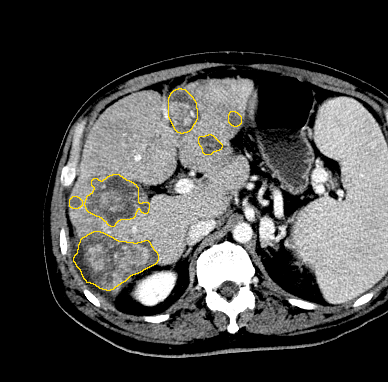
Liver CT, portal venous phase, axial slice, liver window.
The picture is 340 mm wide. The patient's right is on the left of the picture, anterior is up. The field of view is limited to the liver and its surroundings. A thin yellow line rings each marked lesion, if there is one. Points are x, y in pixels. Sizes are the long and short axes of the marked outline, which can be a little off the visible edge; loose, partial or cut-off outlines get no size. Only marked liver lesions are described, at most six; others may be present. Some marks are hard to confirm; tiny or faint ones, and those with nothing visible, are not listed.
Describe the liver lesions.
This slice shows six marked areas, which belong to two liver lesions. (1a) Hypoattenuating part, 7.4 x 4.9 cm, in the right hepatic lobe, at (103, 261). (1b) Hypoattenuating, poorly enhancing part in the right hepatic lobe, 5.6 x 4.5 cm overall, at (115, 198). (1c) Ovoid slightly hypoattenuating part, 3.8 x 2.5 cm, mostly in the left hepatic lobe, at (182, 108). (2) 2.1 x 1.6 cm poorly enhancing, hypoattenuating lesion in the left lobe, at (209, 144). (1d) 1.3 x 1.1 cm round hypoattenuating, poorly enhancing part in the left hepatic lobe, at (234, 118). (1e) 1.1 x 1.0 cm round hypoattenuating, poorly enhancing part in the right lobe, at (75, 202).
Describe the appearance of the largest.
Part 1a is hypoattenuating to the liver parenchyma by about 25 HU (60 versus 85 HU). It enhances only in part, measuring from about 20 to 90 HU.